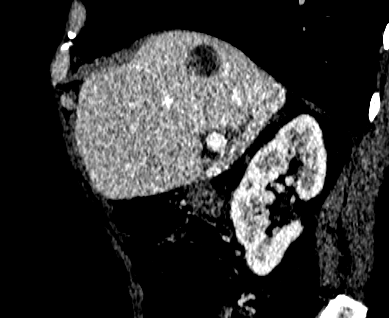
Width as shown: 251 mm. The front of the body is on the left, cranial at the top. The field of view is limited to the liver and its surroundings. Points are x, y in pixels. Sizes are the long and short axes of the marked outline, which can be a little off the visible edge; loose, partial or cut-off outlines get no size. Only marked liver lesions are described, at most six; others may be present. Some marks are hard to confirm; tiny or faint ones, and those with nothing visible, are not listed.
Liver CT, portal venous phase, sagittal reconstruction, narrow liver window (level 100, width 150 HU).
On this image: There is a poorly enhancing, hypoattenuating lesion in the liver, measuring about 2.3 x 2.2 cm. It is hypoattenuating to the liver parenchyma by about 70 HU (45 versus 115 HU).
IMPRESSION: Poorly enhancing, hypoattenuating lesion in the liver, up to 2.3 cm here.